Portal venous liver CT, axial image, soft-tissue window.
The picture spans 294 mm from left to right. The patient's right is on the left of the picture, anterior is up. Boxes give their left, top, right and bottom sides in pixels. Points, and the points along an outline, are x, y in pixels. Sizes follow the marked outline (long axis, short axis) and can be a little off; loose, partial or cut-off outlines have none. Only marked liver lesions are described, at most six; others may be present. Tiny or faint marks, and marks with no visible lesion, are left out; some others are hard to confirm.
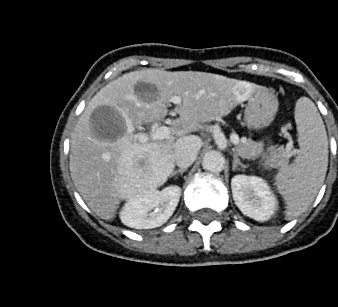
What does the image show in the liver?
Four marked liver lesions are seen on this slice. (1) Hyperattenuating lesion, mostly in the right hepatic lobe, at (146, 167). (2) Rounded hypoattenuating mass, 3.4 x 3.1 cm, in the right lobe, outline (99, 106) (110, 106) (114, 108) (119, 112) (124, 119) (126, 130) (120, 137) (115, 140) (110, 141) (99, 139) (93, 136) (91, 133) (89, 125) (89, 118) (92, 111). (3) Hypoattenuating lesion, 2.4 x 1.8 cm, in the liver, outline (138, 81) (146, 81) (154, 84) (159, 91) (159, 96) (157, 99) (151, 102) (145, 102) (140, 100) (134, 91) (134, 86). (4) Hyperattenuating lesion in the left lobe, at (242, 90).
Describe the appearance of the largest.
Lesion 1 measures about 135 HU against about 115 HU in the liver around it.